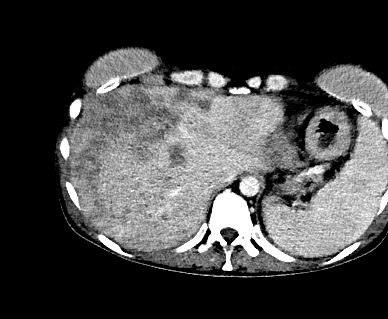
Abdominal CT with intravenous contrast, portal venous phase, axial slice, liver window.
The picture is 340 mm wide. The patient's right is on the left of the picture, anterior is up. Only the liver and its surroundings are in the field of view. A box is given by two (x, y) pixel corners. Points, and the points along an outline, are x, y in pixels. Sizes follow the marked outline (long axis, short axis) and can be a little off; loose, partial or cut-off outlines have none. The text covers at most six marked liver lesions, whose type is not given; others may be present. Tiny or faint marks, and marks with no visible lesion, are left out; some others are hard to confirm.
At least two marked liver lesions are seen on this slice. (1) Large hypoattenuating lesion mostly in the right hepatic lobe, at (148, 118). (2) Hypoattenuating, poorly enhancing lesion, 20 x 16 mm, in the liver, within (168, 143)-(185, 165). Lesion 1 measures about 65 HU against about 85 HU in the liver around it. It could be a cluster of lesions or two adjacent lesions that have merged.